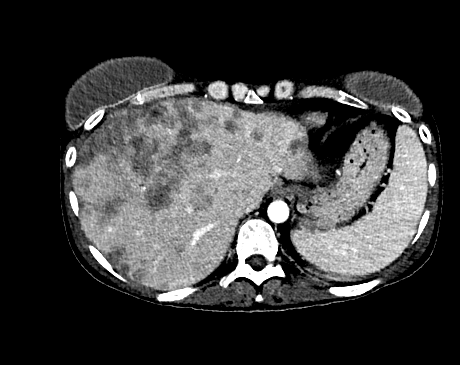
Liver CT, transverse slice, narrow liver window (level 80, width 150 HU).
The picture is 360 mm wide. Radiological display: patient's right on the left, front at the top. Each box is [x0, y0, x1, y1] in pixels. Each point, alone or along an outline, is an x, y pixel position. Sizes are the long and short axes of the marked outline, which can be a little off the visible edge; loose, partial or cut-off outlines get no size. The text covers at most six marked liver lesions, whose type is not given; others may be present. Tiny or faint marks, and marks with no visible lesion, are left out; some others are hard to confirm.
Findings: This slice shows at least seven marked areas, which belong to at least five liver lesions. (1a) Hypoattenuating part mainly in the right lobe, 110 by 83 mm overall, outline 194,101 200,102 203,112 216,120 198,132 211,147 204,157 204,168 189,175 169,206 152,211 145,205 145,185 127,159 111,161 98,154 87,163 82,161 89,139 118,115 149,102 171,109 177,102. (1b) Hypoattenuating part, in the right lobe, at (106, 208). (2) 21 by 16 mm hypoattenuating lesion mainly in the right lobe, outline 197,184 203,185 205,191 210,195 212,199 211,204 204,209 195,209 192,203 193,188. (3) Hypoattenuating lesion, 19 by 13 mm, in the left lobe, outline 235,110 240,112 240,117 237,121 240,127 238,130 234,132 229,132 224,128 223,124 226,120 233,117 233,112. (1c) 20 by 13 mm hypoattenuating part in the right hepatic lobe, posteriorly, outline 115,247 123,248 123,261 127,266 126,269 123,269 110,258 109,254. (4) Hypoattenuating lesion in the left lobe, at (298, 146). It is larger on the slices below. Part 1a is hypoattenuating to the liver parenchyma by about 30 HU (70 versus 100 HU). It may consist of adjoining lesions.
IMPRESSION: Multiple liver lesions in both lobes, up to 11.0 cm here. All are hypoattenuating to the liver.